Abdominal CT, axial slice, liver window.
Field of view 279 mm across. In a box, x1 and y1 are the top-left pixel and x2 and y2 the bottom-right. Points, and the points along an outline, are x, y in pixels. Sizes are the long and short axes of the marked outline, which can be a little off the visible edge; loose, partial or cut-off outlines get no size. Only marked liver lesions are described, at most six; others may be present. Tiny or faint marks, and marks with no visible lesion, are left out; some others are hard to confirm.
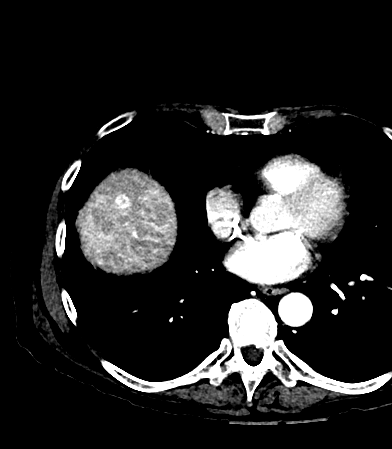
Description: Hyperattenuating lesion in the right hepatic lobe. Position: (122, 201).
Impression: Hyperattenuating lesion in the right hepatic lobe on this slice.